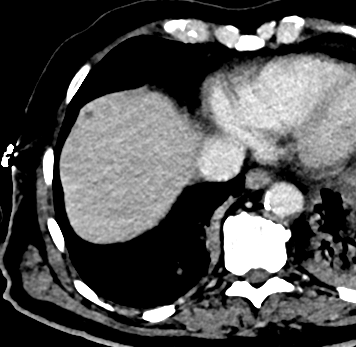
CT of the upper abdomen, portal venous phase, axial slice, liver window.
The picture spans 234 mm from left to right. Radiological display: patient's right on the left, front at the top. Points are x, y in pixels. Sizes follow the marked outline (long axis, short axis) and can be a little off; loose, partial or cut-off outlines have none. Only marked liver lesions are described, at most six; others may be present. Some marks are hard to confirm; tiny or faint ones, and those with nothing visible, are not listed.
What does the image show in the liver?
This slice shows a hypoattenuating lesion in the right hepatic lobe, anteriorly, about 6 mm. At this size it is too small to characterize.
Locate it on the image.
Location on the image: (88, 114).